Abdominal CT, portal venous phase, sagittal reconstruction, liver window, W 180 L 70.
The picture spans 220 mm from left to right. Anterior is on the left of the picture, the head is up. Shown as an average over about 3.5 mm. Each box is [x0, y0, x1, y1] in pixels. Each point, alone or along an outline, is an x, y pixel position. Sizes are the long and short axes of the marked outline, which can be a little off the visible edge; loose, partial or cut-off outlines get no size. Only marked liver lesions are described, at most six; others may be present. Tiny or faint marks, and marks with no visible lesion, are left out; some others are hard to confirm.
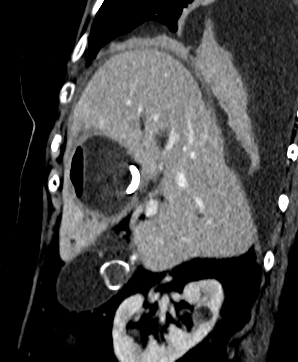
On this image: This plane shows two marked liver lesions. (1) 62 x 49 mm hypoattenuating lesion in the liver, within [70, 135, 138, 216]. (2) Hypoattenuating lesion in the liver, at (161, 139). This plane passes near its edge. Lesion 1 measures about 15 HU against about 80 HU in the liver around it. It is heterogeneous. A markedly hyperattenuating focus of over 1000 HU lies within it at (135, 173).
Conclusion: Two liver lesions, the largest 6.2 cm on this plane.